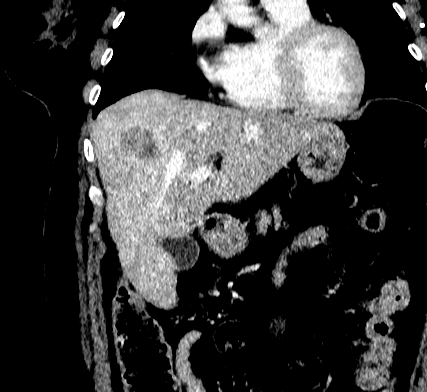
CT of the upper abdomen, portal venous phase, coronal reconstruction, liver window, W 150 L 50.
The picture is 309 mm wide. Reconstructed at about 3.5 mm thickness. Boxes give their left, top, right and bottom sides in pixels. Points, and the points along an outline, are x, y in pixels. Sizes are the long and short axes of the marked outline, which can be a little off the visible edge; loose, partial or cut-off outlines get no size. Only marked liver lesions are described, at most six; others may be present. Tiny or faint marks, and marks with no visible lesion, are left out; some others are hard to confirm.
Findings: This plane shows a hypoattenuating lesion mostly in the right hepatic lobe, about 29 x 22 mm. It measures about 55 HU against about 85 HU in the liver around it. It lies within left=121, top=127, right=156, bottom=159.
IMPRESSION: Hypoattenuating lesion mostly in the right hepatic lobe, 2.9 cm on this plane.